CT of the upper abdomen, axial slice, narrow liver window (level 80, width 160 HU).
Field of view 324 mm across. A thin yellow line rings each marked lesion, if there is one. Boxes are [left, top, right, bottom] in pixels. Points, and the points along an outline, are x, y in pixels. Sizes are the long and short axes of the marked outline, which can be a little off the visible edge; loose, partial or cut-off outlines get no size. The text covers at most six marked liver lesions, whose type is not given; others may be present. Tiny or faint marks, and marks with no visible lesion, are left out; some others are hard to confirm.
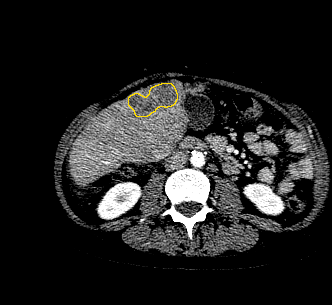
On this image: There is a lobulated hypoattenuating lesion in the liver, measuring about 48 x 22 mm overall. It measures about 65 HU against about 85 HU in the liver around it. It could be a cluster of lesions or two adjacent lesions that have merged.
Summary: Lobulated hypoattenuating lesion in the liver, up to 4.8 cm here.